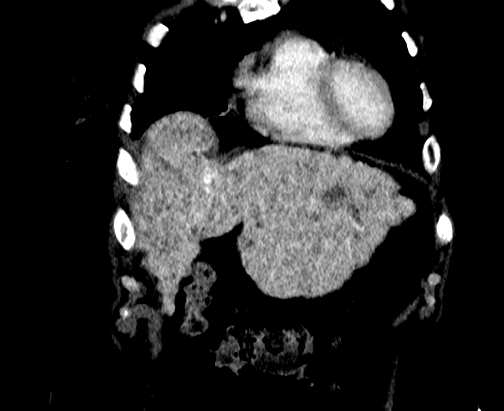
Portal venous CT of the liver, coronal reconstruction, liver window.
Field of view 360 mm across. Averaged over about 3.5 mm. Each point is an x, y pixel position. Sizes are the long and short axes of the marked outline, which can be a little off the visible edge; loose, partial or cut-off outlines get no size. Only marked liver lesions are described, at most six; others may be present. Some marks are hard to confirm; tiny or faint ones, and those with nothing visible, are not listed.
This plane shows three marked liver lesions. (1) Oval hypoattenuating lesion, 1.6 x 1.1 cm, in the left liver lobe, at (336, 194). (2) 0.4 cm hypoattenuating lesion in the left hepatic lobe, at (250, 242). (3) Hypoattenuating lesion, 0.3 cm, in the left hepatic lobe, at (258, 225). Lesions 2 and 3 are too small to characterize. Lesion 1 measures about 65 HU against about 115 HU in the liver around it.